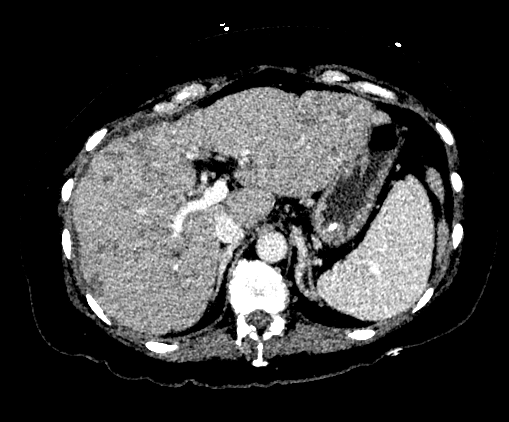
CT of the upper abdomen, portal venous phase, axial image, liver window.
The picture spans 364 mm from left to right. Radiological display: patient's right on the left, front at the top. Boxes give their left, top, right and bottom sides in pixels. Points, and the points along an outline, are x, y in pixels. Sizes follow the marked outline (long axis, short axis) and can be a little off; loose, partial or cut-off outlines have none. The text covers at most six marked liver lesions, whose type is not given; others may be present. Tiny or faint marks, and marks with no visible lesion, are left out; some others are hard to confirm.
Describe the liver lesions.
Two marked liver lesions are seen on this slice. (1) 1.2 x 0.9 cm ovoid hypoattenuating, poorly enhancing lesion in the right hepatic lobe, toward the back, outline (94, 276) (102, 282) (102, 287) (99, 292) (94, 291) (90, 284) (90, 279). (2) Hypoattenuating lesion, 0.3 cm, in the left liver lobe, within left=332, top=148, right=335, bottom=152. At this size, lesion 2 is too small to characterize.
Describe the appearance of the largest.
Lesion 1's attenuation is about 60 HU; the adjacent liver is about 95 HU.